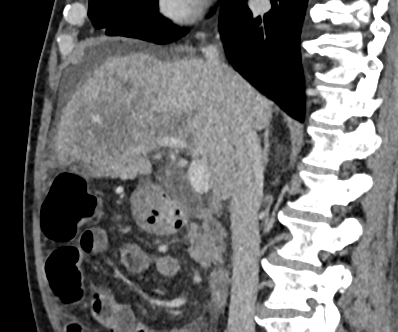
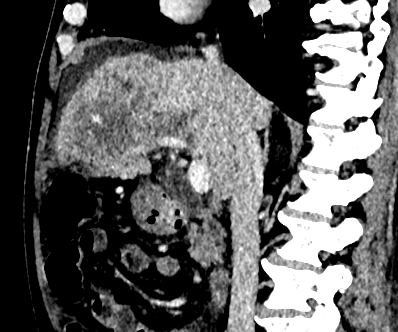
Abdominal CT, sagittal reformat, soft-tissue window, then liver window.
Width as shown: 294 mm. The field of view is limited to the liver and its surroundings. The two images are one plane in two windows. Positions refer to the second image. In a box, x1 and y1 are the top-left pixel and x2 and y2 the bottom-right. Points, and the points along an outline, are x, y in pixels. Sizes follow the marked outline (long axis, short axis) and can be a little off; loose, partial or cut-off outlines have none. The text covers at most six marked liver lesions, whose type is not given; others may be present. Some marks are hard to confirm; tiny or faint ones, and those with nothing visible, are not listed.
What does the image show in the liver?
This plane shows a large faintly hypoattenuating lesion in the left hepatic lobe.
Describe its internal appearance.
It is hypoattenuating to the liver parenchyma by about 15 HU (60 versus 75 HU). Its attenuation is heterogeneous, from about 35 to 90 HU.
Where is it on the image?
Position: (108, 132).